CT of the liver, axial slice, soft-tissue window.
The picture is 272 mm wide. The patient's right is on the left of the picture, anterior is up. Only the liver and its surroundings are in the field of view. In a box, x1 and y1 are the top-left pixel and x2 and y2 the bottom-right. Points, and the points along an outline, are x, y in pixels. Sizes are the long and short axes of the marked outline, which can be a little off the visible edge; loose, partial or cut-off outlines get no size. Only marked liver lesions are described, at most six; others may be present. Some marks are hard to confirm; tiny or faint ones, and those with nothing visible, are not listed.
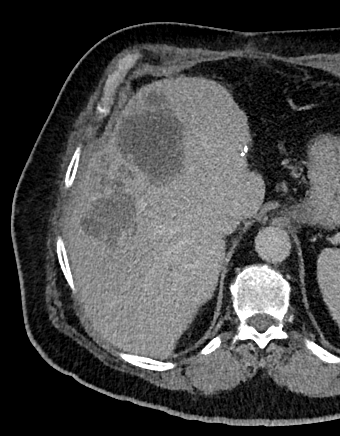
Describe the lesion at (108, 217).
Lobulated hypoattenuating mass lesion in the right lobe, about 74 by 44 mm overall. Its attenuation is about 30 HU; the adjacent liver is about 60 HU. Its outline is notched, as when neighboring lesions touch.
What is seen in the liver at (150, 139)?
Oval hypoattenuating lesion in the liver, about 76 by 55 mm. It measures about 15 HU against about 65 HU in the liver around it.